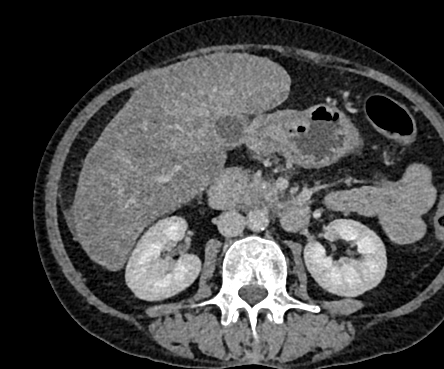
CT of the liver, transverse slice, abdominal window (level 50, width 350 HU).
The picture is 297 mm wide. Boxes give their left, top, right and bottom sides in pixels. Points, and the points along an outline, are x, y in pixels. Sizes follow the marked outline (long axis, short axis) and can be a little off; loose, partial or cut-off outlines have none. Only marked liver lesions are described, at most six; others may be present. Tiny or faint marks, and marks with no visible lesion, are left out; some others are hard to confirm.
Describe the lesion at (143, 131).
Large heterogeneous mass lesion mostly in the right hepatic lobe, subcapsular. It may consist of adjoining lesions.
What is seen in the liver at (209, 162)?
Hypoattenuating lesion in the liver. It measures about 35 HU against about 55 HU in the liver around it.